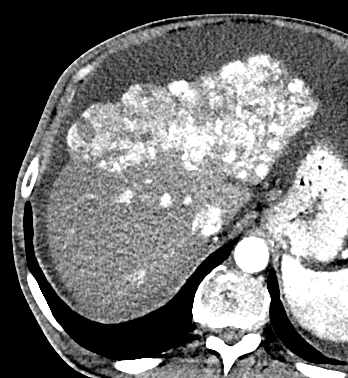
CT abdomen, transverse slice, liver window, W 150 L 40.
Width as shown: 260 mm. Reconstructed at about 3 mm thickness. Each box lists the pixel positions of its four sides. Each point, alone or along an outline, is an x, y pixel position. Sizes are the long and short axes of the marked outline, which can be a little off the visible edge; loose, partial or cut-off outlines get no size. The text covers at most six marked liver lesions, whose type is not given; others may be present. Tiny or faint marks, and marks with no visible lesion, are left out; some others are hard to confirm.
Findings: Three marked liver lesions are seen on this slice. (1) 18.8 x 9.2 cm hyperattenuating lesion in the liver, outline (252, 56) (275, 58) (294, 79) (307, 85) (314, 99) (311, 116) (293, 133) (261, 179) (240, 181) (222, 173) (194, 171) (177, 148) (168, 148) (122, 172) (94, 170) (69, 151) (69, 129) (94, 105) (114, 105) (137, 83) (168, 85) (175, 80) (192, 80). (2) 1.7 x 1.4 cm hyperattenuating lesion in the right hepatic lobe, posteriorly, outline (134, 269) (142, 269) (146, 275) (145, 282) (139, 287) (130, 287) (127, 284) (127, 275). (3) 1.3 x 0.9 cm ovoid hyperattenuating lesion in the liver, outline (163, 193) (169, 193) (172, 196) (172, 200) (169, 206) (166, 208) (162, 208) (159, 205) (159, 199). Lesion 1's attenuation is about 80 HU; the adjacent liver is about 25 HU. Its attenuation is heterogeneous.
Summary: Multiple liver lesions in both lobes, up to 18.8 cm here. All are hyperattenuating to the liver.